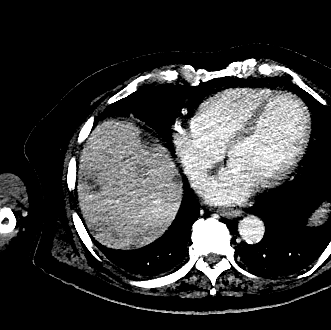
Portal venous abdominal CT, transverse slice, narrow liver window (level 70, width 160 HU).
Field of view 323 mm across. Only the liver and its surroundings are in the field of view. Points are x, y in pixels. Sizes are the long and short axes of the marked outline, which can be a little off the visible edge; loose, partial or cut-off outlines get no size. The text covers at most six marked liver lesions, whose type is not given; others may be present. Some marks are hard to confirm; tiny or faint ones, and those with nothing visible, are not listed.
Findings: This slice shows at least four marked liver lesions. (1) Rounded hypoattenuating focal lesion, in the liver, abutting the liver capsule, at (148, 140). This slice passes near its lower end. (2) 20 x 14 mm poorly enhancing, hypoattenuating focal lesion in the right lobe, at (92, 182). (3) Slightly hypoattenuating focal lesion in the right lobe, posteriorly, subcapsular, at (96, 231). This slice passes near its upper end. (4) Hypoattenuating focal lesion, 8 mm, in the liver, at (176, 179). Lesion 4 is too small to characterize. Lesion 1 is hypoattenuating to the liver parenchyma by about 55 HU (25 versus 80 HU).
IMPRESSION: Multiple liver lesions. All are hypoattenuating to the liver.